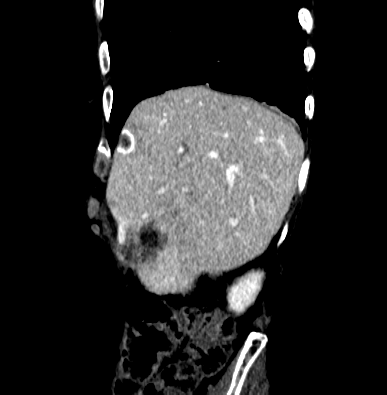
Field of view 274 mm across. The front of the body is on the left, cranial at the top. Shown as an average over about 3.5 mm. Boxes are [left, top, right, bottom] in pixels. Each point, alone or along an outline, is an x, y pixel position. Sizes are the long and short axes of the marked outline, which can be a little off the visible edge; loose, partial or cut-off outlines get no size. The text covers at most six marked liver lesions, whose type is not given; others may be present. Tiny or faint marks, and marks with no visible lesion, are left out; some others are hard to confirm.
Portal venous CT of the liver, sagittal reformat, liver window, W 180 L 110.
Two focal liver lesions are marked on this plane. (1) 35 by 26 mm ovoid hypoattenuating lesion in the right hepatic lobe, toward the front, within [121, 225, 166, 265]. (2) Nearly isoattenuating focal lesion, 19 by 15 mm, in the right hepatic lobe, toward the front, abutting the liver capsule, within [115, 129, 135, 155]. Lesion 1 measures about 70 HU against about 130 HU in the liver around it. It enhances only in part, measuring from about 30 to 100 HU.